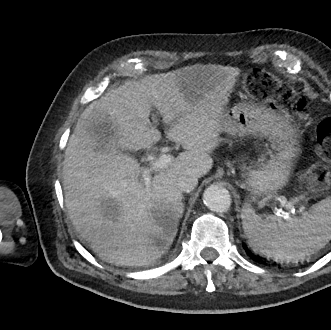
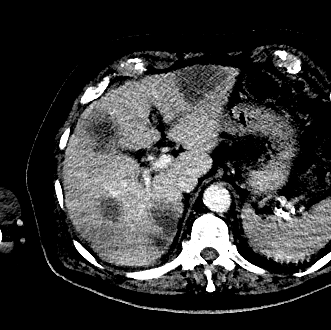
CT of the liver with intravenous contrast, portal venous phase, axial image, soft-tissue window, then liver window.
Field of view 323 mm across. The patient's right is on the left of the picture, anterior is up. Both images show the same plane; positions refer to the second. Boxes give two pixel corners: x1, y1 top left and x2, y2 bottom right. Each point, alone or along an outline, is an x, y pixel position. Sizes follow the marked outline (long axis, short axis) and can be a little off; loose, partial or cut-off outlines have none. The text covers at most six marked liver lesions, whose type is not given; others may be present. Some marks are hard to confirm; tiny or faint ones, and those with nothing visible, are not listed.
FINDINGS: There are at least four marked areas on this slice; they are parts of at least three liver lesions. (1) Ovoid hypoattenuating lesion, 5.0 x 3.6 cm, in the left lobe, within x1=175 y1=65 x2=225 y2=102. (2) Poorly enhancing, hypoattenuating mass, 4.4 x 3.3 cm, in the right liver lobe, within x1=84 y1=109 x2=120 y2=152. (3a) Poorly enhancing, hypoattenuating part, 4.7 x 3.0 cm, mostly in the right hepatic lobe, subcapsular, within x1=149 y1=201 x2=179 y2=248. (3b) Poorly enhancing, hypoattenuating part, 2.7 x 2.2 cm, in the right lobe, within x1=99 y1=197 x2=122 y2=222. Lesion 1 is hypoattenuating to the liver parenchyma by about 45 HU (30 versus 75 HU).
Impression: Multiple liver lesions in both lobes, up to 5.0 cm here. All are hypoattenuating to the liver.